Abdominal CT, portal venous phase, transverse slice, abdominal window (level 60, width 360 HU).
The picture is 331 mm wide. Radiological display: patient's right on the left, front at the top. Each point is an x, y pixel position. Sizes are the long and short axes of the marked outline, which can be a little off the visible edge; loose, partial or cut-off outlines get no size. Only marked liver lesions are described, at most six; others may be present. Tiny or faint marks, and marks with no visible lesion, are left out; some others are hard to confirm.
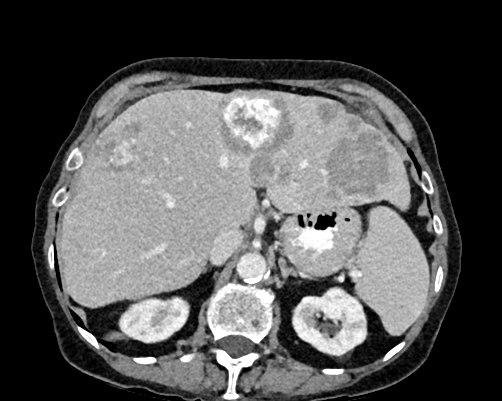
Findings: This slice shows four marked areas, which belong to three liver lesions. (1) Lesion with heterogeneous enhancement, 67 x 48 mm, in the left hepatic lobe, abutting the liver capsule, at (257, 124). (2a) Hypoattenuating part, 57 x 44 mm, in the left liver lobe, at (358, 163). (3) Lesion with heterogeneous contrast enhancement in the liver, at (119, 153). It is larger on the slices above. (2b) 16 x 14 mm hypoattenuating part in the left lobe, abutting the liver capsule, at (328, 112). Lesion 1's values run from about 75 to 235 HU.
IMPRESSION: Multiple liver lesions, up to 6.7 cm here.